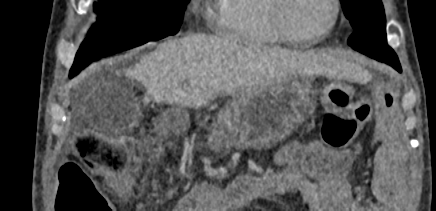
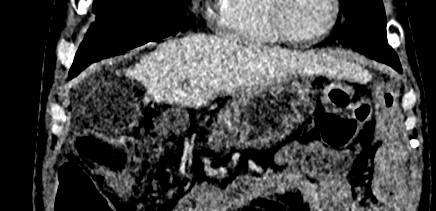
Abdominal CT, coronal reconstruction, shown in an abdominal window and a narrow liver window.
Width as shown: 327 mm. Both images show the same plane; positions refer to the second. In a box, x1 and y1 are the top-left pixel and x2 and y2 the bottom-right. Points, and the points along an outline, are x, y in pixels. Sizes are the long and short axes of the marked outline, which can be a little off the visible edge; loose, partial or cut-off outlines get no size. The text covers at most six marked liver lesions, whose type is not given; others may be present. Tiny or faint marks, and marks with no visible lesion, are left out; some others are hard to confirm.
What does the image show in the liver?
This plane shows a hypoattenuating lesion in the left liver lobe.
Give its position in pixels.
Position: (179, 82).